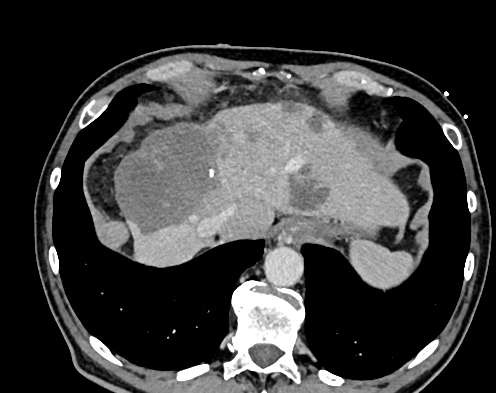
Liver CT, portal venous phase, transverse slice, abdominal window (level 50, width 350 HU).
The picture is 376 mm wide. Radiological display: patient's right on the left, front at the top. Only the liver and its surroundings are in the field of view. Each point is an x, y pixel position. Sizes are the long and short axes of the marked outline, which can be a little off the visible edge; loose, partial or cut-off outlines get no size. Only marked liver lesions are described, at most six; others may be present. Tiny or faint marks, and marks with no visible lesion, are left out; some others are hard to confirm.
Five focal liver lesions are marked on this slice. (1) Large hypoattenuating, poorly enhancing lesion in the liver, at (163, 186). (2) Hypoattenuating mass, 35 by 31 mm, in the left lobe, at (307, 192). (3) Hypoattenuating, poorly enhancing lesion in the left lobe, subcapsular, at (288, 108). It is larger on the slices below. (4) Rounded hypoattenuating focal lesion, 15 by 14 mm, in the left hepatic lobe, at (315, 122). (5) 12 by 10 mm hypoattenuating focal lesion in the left hepatic lobe, at (251, 135). Lesion 1's attenuation is about 45 HU; the adjacent liver is about 100 HU.